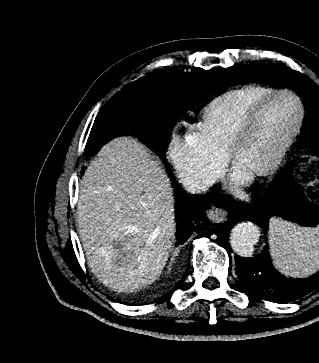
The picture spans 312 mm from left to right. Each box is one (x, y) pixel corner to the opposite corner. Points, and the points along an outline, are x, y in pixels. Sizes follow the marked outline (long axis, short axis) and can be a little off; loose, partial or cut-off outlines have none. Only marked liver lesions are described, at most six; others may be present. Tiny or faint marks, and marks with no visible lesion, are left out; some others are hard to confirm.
Abdominal CT, portal venous phase, axial image, liver window.
Findings: Hypoattenuating lesion in the right liver lobe, posteriorly. It is larger on the slices below. Its attenuation is about 85 HU; the adjacent liver is about 110 HU. It lies at (126, 255).
Impression: Hypoattenuating lesion in the right liver lobe on this slice.